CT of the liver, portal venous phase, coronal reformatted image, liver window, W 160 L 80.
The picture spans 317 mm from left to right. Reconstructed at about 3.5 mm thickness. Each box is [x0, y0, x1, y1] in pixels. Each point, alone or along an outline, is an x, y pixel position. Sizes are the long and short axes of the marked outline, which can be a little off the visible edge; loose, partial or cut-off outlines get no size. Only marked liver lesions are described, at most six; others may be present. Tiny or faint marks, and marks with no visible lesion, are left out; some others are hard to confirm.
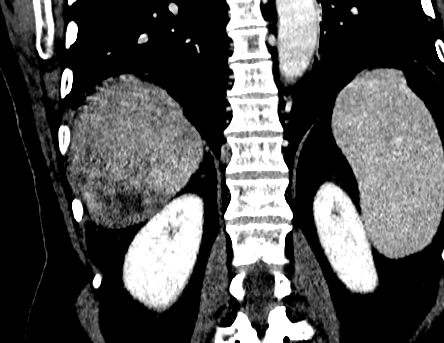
On this image: One marked liver lesion appears as at least two separate parts on this plane. (1a) Hypoattenuating part, 45 x 32 mm, in the right liver lobe, subcapsular, within [95, 179, 156, 226]. (1b) 10 x 9 mm hypoattenuating part in the right hepatic lobe, within [74, 172, 88, 184]. Part 1a measures about 45 HU against about 75 HU in the liver around it. It is partially enhancing, ranging from about 10 to 70 HU.